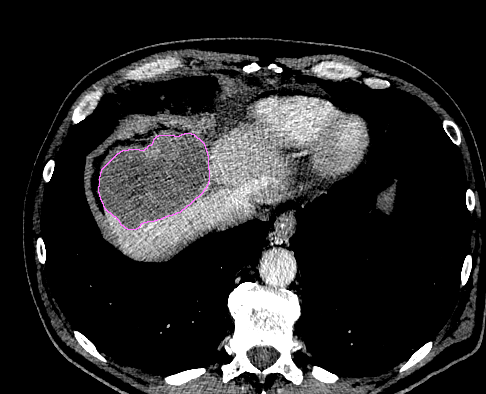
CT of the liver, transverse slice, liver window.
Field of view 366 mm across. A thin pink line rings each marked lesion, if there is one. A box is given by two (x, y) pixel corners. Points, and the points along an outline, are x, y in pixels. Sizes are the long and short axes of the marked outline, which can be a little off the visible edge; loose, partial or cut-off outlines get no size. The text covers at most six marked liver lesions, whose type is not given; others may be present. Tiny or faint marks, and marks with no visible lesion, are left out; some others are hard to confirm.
- Findings: This slice shows an ovoid hypoattenuating mass mainly in the right lobe, about 8.8 x 5.8 cm.
- Appearance: Its attenuation is about 45 HU; the adjacent liver is about 85 HU.
- Impression: Ovoid hypoattenuating mass mainly in the right lobe, 8.8 cm on this slice.